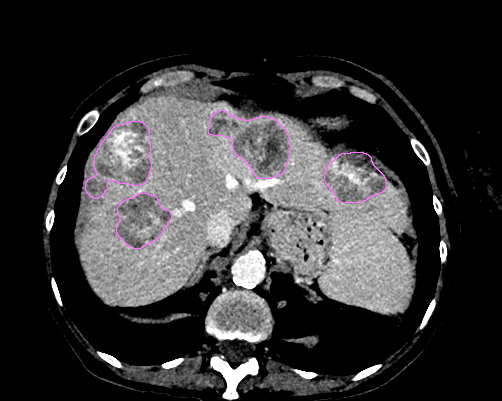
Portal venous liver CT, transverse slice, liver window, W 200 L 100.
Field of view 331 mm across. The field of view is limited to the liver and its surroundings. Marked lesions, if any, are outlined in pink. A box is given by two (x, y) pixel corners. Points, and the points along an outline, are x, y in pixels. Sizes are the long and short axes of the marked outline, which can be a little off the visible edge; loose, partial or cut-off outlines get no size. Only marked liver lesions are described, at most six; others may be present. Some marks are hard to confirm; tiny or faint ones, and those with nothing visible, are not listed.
Description: There are four marked areas on this slice; they are parts of three liver lesions. (1) Lobulated hypoattenuating mass lesion in the left liver lobe, 5.9 x 3.4 cm overall, at (263, 142). (2a) Lobulated part with heterogeneous enhancement, 5.9 x 3.7 cm overall, in the liver, at (124, 156). (3) 4.1 x 3.3 cm heterogeneously enhancing mass lesion in the left liver lobe, at (352, 177). (2b) Rounded hypoattenuating part, 3.7 x 3.2 cm, mainly in the right lobe, at (142, 221). Lesion 1 measures about 90 HU against about 130 HU in the liver around it. It shows heterogeneous contrast enhancement, from about 55 to 125 HU. It may consist of adjoining lesions.
IMPRESSION: Multiple liver lesions in both lobes, up to 5.9 cm here.